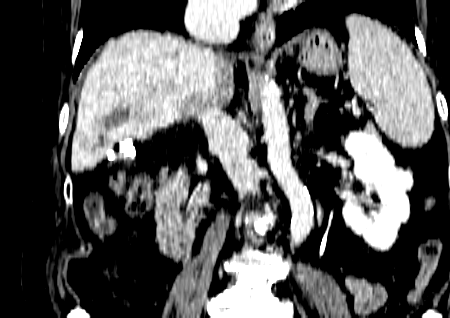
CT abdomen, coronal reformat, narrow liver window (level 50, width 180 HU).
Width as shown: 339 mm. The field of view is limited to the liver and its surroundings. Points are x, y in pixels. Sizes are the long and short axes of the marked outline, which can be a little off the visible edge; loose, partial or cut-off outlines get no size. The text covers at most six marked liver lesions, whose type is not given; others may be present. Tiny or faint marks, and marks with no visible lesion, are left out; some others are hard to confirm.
FINDINGS: Hypoattenuating lesion in the right liver lobe, about 2.9 x 1.5 cm. Its attenuation is about 45 HU; the adjacent liver is about 100 HU.
Summary: Hypoattenuating lesion in the right liver lobe, 2.9 cm on this plane.